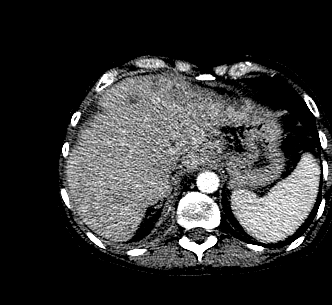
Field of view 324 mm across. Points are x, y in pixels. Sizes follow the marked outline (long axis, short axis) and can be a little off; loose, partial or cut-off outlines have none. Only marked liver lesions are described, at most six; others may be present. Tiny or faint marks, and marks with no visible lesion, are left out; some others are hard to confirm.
Liver CT, transverse slice, liver window, W 160 L 80.
- Findings: A hypoattenuating lesion is seen in the liver; it measures about 9 mm on this slice.
- Position: (132, 99).
- Impression: Hypoattenuating lesion, 9 mm, in the liver.